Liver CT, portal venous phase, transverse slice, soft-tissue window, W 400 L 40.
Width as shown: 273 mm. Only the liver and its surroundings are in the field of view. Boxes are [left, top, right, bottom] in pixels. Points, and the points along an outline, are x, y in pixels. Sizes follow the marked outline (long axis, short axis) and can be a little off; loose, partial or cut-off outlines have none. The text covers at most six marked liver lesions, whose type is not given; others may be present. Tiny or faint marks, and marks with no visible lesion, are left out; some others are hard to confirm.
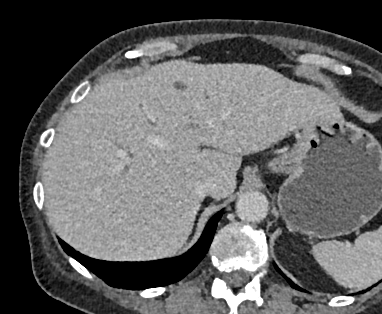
On this image: There is an ovoid hypoattenuating lesion in the liver, measuring about 10 by 6 mm. Outline: 175,82 182,82 186,85 186,87 183,90 177,89 174,87.
Summary: Ovoid hypoattenuating lesion in the liver, 1.0 cm on this slice.